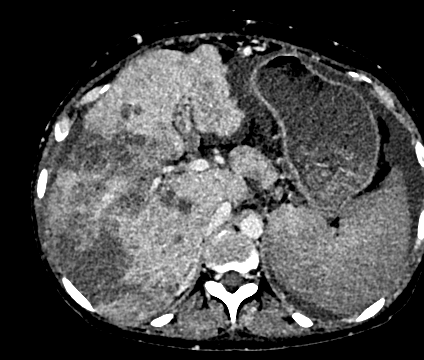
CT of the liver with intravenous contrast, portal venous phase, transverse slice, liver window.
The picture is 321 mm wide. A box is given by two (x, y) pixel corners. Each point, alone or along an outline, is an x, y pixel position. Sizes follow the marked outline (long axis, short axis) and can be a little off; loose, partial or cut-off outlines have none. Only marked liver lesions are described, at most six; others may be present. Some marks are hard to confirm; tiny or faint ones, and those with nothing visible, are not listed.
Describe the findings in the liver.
This slice shows five marked areas, which belong to three liver lesions. (1a) Large hypoattenuating part, mainly in the right lobe, at (87, 240). (1b) Oval poorly enhancing, hypoattenuating part, 17 x 11 mm, in the liver, outline (126, 104) (137, 105) (142, 110) (139, 114) (132, 113) (126, 119) (124, 119) (120, 113) (120, 110) (122, 106). (1c) Hypoattenuating part in the right liver lobe, posteriorly, at (160, 289). (2) 7 mm hypoattenuating lesion in the left lobe, outline (207, 81) (211, 83) (211, 87) (208, 89) (204, 88) (203, 86) (203, 84). (3) 5 mm hypoattenuating lesion in the liver, outline (177, 236) (181, 237) (180, 241) (176, 241) (175, 239). At this size, lesions 2 and 3 are too small to characterize.
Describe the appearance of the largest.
Part 1a is hypoattenuating to the liver parenchyma by about 40 HU (50 versus 90 HU). It is partially enhancing, ranging from about 30 to 85 HU. It could be a cluster of lesions or two adjacent lesions that have merged.